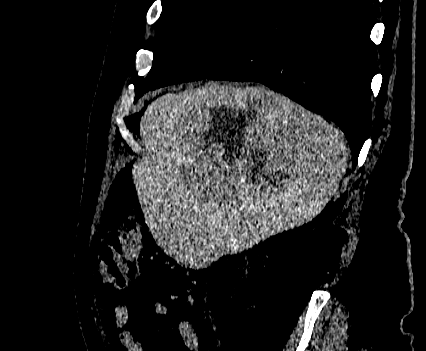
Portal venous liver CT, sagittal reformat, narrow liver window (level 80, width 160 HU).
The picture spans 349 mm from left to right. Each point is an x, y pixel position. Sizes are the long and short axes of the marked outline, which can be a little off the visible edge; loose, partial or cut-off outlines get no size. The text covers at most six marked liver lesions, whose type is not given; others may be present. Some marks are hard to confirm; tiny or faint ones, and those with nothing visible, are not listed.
Large lobulated hypoattenuating mass lesion in the right hepatic lobe. Its attenuation is about 65 HU; the adjacent liver is about 85 HU. It is partially enhancing, ranging from about 20 to 95 HU. Its outline is notched, as when neighboring lesions touch. Position: (243, 143).